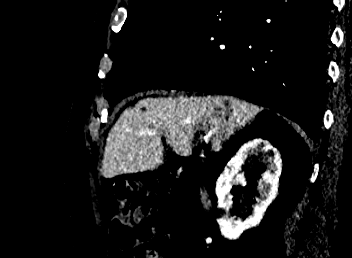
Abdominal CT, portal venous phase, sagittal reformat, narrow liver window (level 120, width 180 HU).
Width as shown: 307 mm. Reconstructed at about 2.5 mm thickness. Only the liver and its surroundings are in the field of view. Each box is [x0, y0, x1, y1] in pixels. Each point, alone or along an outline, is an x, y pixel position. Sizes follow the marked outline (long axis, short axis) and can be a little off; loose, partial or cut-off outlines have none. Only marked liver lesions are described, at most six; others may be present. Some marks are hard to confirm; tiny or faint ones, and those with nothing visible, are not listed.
FINDINGS: Two marked liver lesions are seen on this plane. (1) 1.8 x 1.3 cm ovoid hypoattenuating lesion in the liver, within [214, 100, 231, 118]. (2) Hypoattenuating lesion, 0.4 cm, in the liver, within [141, 107, 144, 110]. Lesion 2 is too small to characterize. Lesion 1's attenuation is about 95 HU; the adjacent liver is about 130 HU.
Impression: Two liver lesions, the largest 1.8 cm on this plane.